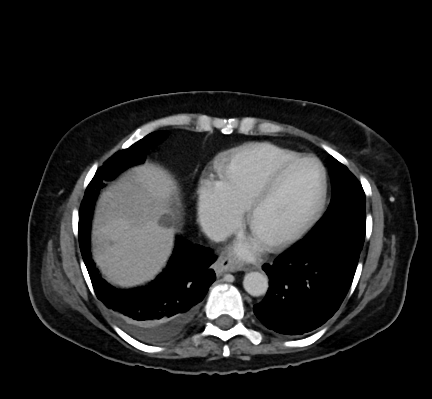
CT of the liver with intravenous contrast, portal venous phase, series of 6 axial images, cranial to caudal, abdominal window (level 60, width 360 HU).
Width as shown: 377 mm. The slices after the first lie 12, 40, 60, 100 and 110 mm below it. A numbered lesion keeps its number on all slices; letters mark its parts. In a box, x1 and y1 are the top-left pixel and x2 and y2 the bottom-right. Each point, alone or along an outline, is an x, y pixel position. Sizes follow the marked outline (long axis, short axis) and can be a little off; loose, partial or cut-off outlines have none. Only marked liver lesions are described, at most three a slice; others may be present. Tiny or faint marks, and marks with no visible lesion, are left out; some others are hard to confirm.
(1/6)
(1) A rounded hypoattenuating lesion is seen in the liver; it measures about 14 by 13 mm on this slice. Its attenuation is about 10 HU; the adjacent liver is about 75 HU. Its margin is well defined. Location on the image: x1=158 y1=213 x2=173 y2=227.
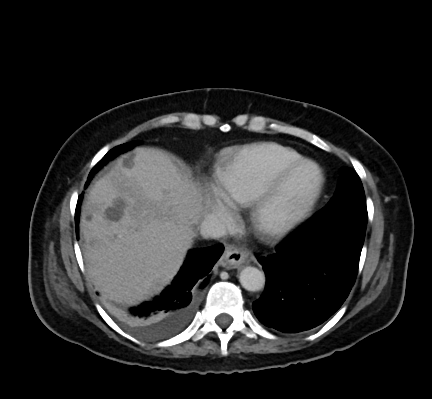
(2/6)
This slice shows at least three marked liver lesions. (2) Oval hypoattenuating focal lesion, in the right lobe, at (115, 212). This slice passes near its upper end. (3) 14 by 11 mm oval hypoattenuating lesion in the liver, within x1=122 y1=153 x2=134 y2=168. (4) 7 mm hypoattenuating focal lesion in the right lobe, within x1=85 y1=214 x2=92 y2=220. At this size, lesion 4 is too small to characterize. Lesion 2 measures about 15 HU against about 75 HU in the liver around it. It is well defined.
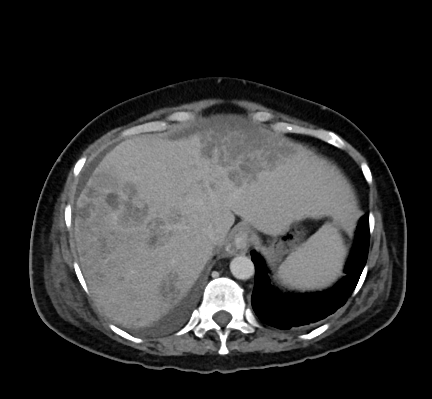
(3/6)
There are at least five marked areas on this slice; they are parts of at least three liver lesions. (2a) Poorly enhancing, hypoattenuating part, 86 by 60 mm, in the left hepatic lobe, subcapsular, within x1=200 y1=115 x2=296 y2=186. (2b) Hypoattenuating part in the right lobe, 65 by 60 mm overall, within x1=75 y1=172 x2=148 y2=237. (2c) Hypoattenuating part, 38 by 19 mm overall, mostly in the right hepatic lobe, outline 172,211 175,211 179,215 179,218 176,222 171,222 167,220 165,221 162,226 162,230 164,233 163,243 155,247 149,246 146,242 146,238 150,232 148,222 157,217 165,219. Part 2a measures about 45 HU against about 90 HU in the liver around it.
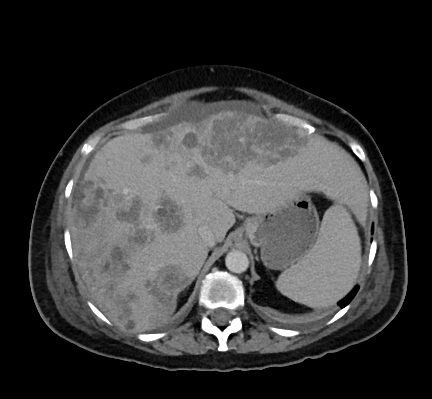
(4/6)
This slice shows six marked areas, which belong to two liver lesions. (2a) Large hypoattenuating part in the right lobe, at (103, 268). (2b) Large hypoattenuating, poorly enhancing part, mainly in the left lobe, at (234, 138). (5) 44 by 32 mm poorly enhancing, hypoattenuating lesion mainly in the right lobe, subcapsular, within x1=145 y1=265 x2=190 y2=313. Part 2a is hypoattenuating to the liver parenchyma by about 25 HU (50 versus 75 HU). It may consist of adjoining lesions.
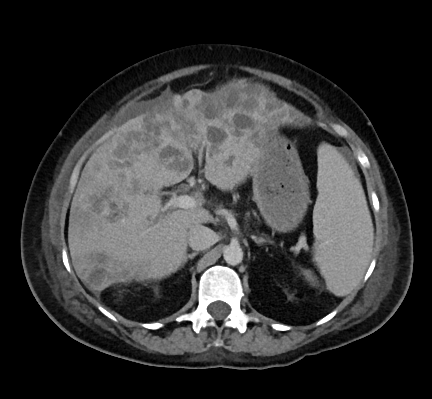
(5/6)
There are at least six marked areas on this slice; they are parts of at least two liver lesions. (2a) Large hypoattenuating part, mostly in the left hepatic lobe, at (167, 131). (2b) 46 by 33 mm hypoattenuating part in the right lobe, posteriorly, subcapsular, within x1=80 y1=252 x2=131 y2=289. (2c) Ovoid hypoattenuating part, 41 by 28 mm, in the right lobe, within x1=82 y1=187 x2=127 y2=222. Part 2a is hypoattenuating to the liver parenchyma by about 30 HU (50 versus 80 HU). It is partially enhancing, ranging from about 25 to 80 HU.
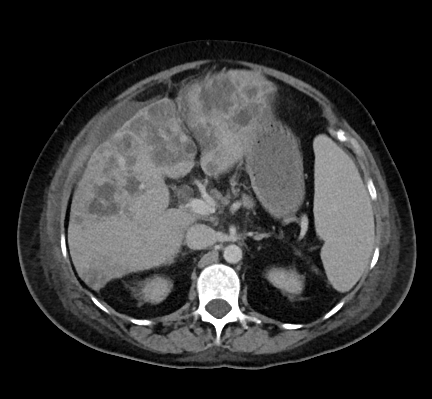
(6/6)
This slice shows four marked areas, which belong to two liver lesions. (2a) Large hypoattenuating part, in the liver, at (157, 129). (2b) Large hypoattenuating, poorly enhancing part in the left liver lobe, at (241, 104). (2c) 33 by 20 mm oval hypoattenuating part in the right hepatic lobe, posteriorly, within x1=81 y1=263 x2=118 y2=287. Part 2a measures about 50 HU against about 80 HU in the liver around it. It enhances only in part, measuring from about 20 to 80 HU.
Impression: The scan holds more than 15 marked liver lesions in both lobes.